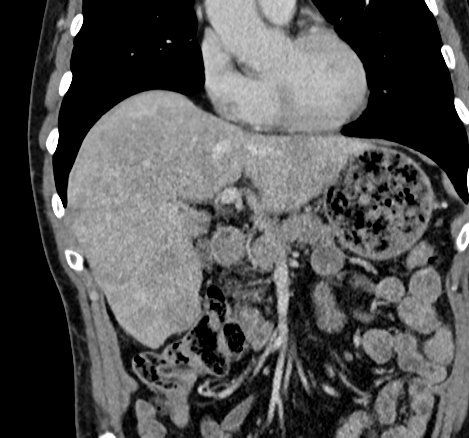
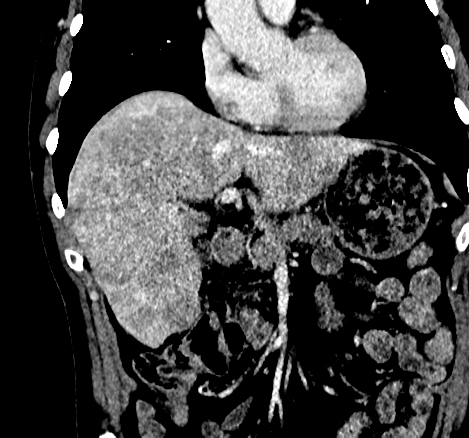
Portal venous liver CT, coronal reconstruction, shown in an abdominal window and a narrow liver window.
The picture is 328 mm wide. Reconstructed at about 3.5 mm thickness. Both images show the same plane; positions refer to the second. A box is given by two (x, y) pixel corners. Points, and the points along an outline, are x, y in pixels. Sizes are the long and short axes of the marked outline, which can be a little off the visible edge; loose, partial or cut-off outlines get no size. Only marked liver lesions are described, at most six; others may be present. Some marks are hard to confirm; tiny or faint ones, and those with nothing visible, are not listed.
FINDINGS: At least five marked liver lesions are seen on this plane. (1) Mildly hypoattenuating lesion, mostly in the right hepatic lobe, at (131, 146). (2) Hypoattenuating mass lesion in the liver, at (165, 261). (3) Hypoattenuating lesion in the liver, at (180, 309). (4) Hypoattenuating lesion, in the right lobe, at (146, 314). (5) Hypoattenuating lesion in the left hepatic lobe, at (327, 170). Lesion 1's attenuation is about 90 HU; the adjacent liver is about 105 HU.
Conclusion: Multiple liver lesions in both lobes. All are hypoattenuating to the liver.